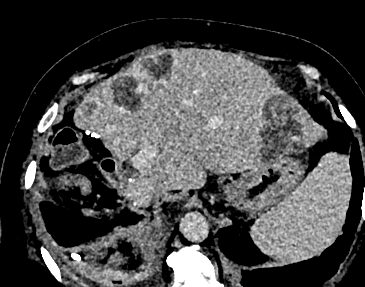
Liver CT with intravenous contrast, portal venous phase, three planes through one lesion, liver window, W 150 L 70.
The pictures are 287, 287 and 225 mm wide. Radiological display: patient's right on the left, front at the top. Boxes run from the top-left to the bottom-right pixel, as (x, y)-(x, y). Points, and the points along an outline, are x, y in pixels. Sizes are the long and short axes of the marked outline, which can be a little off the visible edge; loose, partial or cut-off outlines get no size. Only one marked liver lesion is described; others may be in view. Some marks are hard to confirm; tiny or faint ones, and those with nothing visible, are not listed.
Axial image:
There is a hypoattenuating, poorly enhancing mass in the liver, measuring about 56 by 36 mm. It is hypoattenuating to the liver parenchyma by about 30 HU (50 versus 80 HU). Its outline runs through (276, 95) (284, 95) (290, 98) (297, 107) (297, 118) (302, 125) (301, 141) (304, 145) (303, 156) (301, 160) (282, 160) (276, 163) (266, 164) (262, 162) (260, 158) (260, 131) (266, 123) (263, 108) (266, 102) (271, 97).
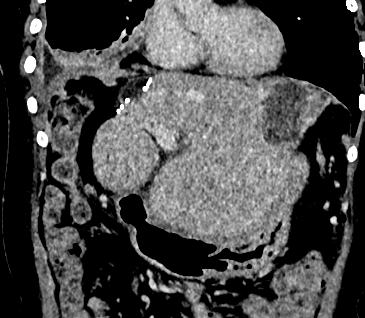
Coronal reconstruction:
Position: (289, 103).
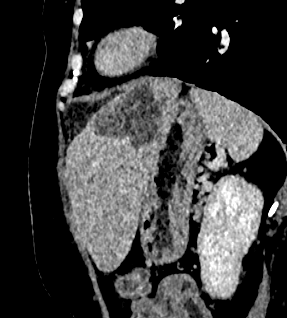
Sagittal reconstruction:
58 by 45 mm. Its outline runs through (139, 83) (146, 83) (154, 98) (163, 103) (162, 129) (158, 137) (150, 143) (139, 145) (138, 147) (136, 147) (131, 143) (131, 141) (127, 137) (108, 137) (107, 135) (96, 133) (95, 120) (99, 113) (112, 108).
IMPRESSION: Hypoattenuating, poorly enhancing mass in the liver.